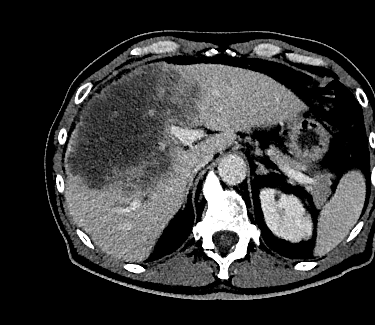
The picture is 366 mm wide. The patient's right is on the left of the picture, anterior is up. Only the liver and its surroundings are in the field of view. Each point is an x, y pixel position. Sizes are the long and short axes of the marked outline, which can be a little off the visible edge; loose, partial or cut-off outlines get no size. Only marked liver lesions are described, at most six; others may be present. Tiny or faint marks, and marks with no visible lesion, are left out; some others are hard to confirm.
Abdominal CT, portal venous phase, axial slice, narrow liver window (level 80, width 180 HU).
A poorly enhancing, hypoattenuating mass lesion is seen mostly in the right hepatic lobe; it measures about 15.2 x 10.6 cm on this slice. Its attenuation is about 35 HU; the adjacent liver is about 90 HU.